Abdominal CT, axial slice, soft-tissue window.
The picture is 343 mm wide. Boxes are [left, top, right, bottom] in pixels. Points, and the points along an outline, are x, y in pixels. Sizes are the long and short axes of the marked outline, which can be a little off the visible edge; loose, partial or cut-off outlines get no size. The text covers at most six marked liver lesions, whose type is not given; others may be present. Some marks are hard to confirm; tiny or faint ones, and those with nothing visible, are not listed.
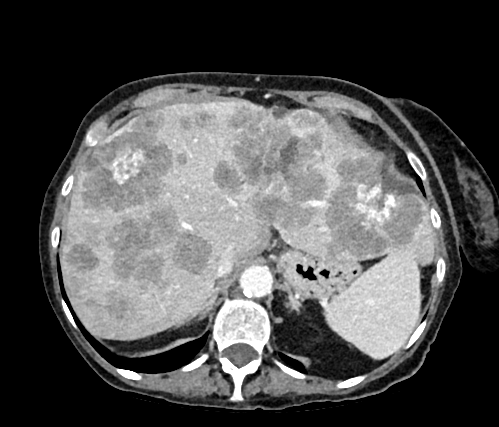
- Findings: This slice shows seven marked areas, which belong to three liver lesions. (1a) Large hypoattenuating part mostly in the left hepatic lobe, at (271, 159). (1b) Hypoattenuating part mainly in the right lobe, 118 x 73 mm overall, within [82, 116, 211, 287]. (2) 23 x 19 mm round hypoattenuating lesion in the right liver lobe, outline 79,243 86,244 97,257 98,262 93,268 80,271 66,261 67,252 73,245. (1c) 18 x 15 mm rounded hypoattenuating part in the right hepatic lobe, posteriorly, outline 111,294 123,298 128,302 128,307 121,317 117,317 112,314 105,306 108,296. (1d) 21 x 8 mm hypoattenuating part in the left lobe, outline 203,113 209,115 210,117 203,125 194,124 189,128 184,128 181,126 180,122 183,118 195,120 200,114. (1e) Hypoattenuating part, 9 mm, in the liver, outline 179,154 184,154 186,156 187,159 185,163 180,164 175,160 176,156.
- Appearance: Part 1a's attenuation is about 95 HU; the adjacent liver is about 135 HU. Its attenuation is heterogeneous, from about 50 to 155 HU. Its outline is notched, as when neighboring lesions touch.
- Impression: Multiple liver lesions in both lobes. All are hypoattenuating to the liver.